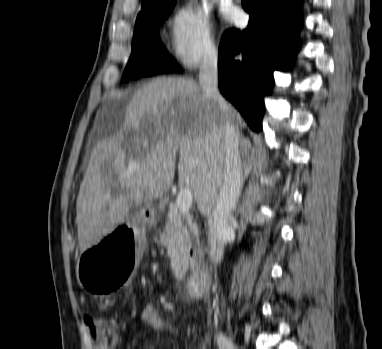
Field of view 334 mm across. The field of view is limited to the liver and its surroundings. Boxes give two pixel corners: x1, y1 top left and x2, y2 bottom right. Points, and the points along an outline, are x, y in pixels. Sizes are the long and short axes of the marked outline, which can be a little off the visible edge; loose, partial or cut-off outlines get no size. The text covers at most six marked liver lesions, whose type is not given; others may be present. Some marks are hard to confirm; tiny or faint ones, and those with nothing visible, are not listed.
Liver CT, portal venous phase, sagittal reformat, soft-tissue window.
- Findings: This plane shows at least three marked areas, which belong to at least two liver lesions. (1a) Hypoattenuating, poorly enhancing part, 9.7 x 4.5 cm overall, in the liver, outline 177,91 196,91 201,97 217,100 225,117 223,125 213,125 204,136 196,139 180,139 173,148 158,142 145,159 125,159 119,148 122,129 136,126 144,111 153,111 160,100. (1b) Poorly enhancing, hypoattenuating part, 4.4 x 1.8 cm overall, in the left lobe, outline 109,151 113,151 115,154 113,160 116,174 114,182 118,183 119,186 122,186 123,189 128,189 128,196 122,196 121,193 120,196 116,196 115,199 112,199 108,188 109,180 100,173 97,160 101,154 108,154. (2) Hypoattenuating lesion, in the left hepatic lobe, at (145, 194). This plane passes near its edge.
- Appearance: Part 1a measures about 45 HU against about 85 HU in the liver around it. It could be a cluster of lesions or two adjacent lesions that have merged.
- Impression: Multiple liver lesions, up to 9.7 cm here. All are hypoattenuating to the liver.